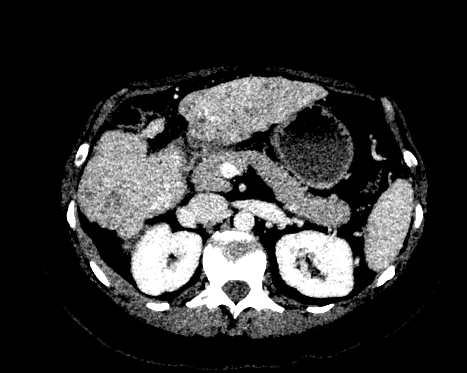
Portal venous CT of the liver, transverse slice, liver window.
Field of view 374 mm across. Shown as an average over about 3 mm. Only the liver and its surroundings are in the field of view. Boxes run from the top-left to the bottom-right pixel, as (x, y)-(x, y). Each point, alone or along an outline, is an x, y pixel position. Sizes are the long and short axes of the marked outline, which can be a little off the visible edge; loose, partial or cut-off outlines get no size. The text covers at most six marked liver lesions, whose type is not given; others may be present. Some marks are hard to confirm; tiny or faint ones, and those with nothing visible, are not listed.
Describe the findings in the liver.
This slice shows at least two marked liver lesions. (1) Hypoattenuating lesion in the right hepatic lobe, at (114, 201). This slice passes near its lower end. (2) Hypoattenuating lesion, 9 by 6 mm, in the right hepatic lobe, outline (85, 188) (92, 192) (92, 195) (90, 197) (87, 197) (84, 194) (83, 192). Lesion 2 is too small to characterize.
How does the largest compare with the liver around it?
Lesion 1 measures about 90 HU against about 115 HU in the liver around it.